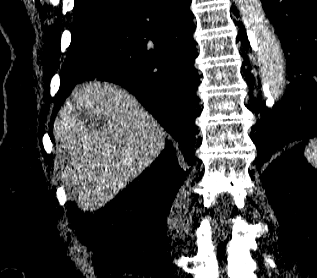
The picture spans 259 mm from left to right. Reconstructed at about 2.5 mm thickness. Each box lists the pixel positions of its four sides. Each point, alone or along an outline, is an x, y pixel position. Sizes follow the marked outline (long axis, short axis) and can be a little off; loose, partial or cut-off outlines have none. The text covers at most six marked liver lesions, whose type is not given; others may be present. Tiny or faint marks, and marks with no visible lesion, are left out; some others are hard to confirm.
CT abdomen, coronal reformatted image, liver window.
{"findings": "An ovoid hypoattenuating focal lesion is seen in the right liver lobe; it measures about 28 by 16 mm on this plane.", "appearance": "It measures about 55 HU against about 90 HU in the liver around it.", "position": "left=74, top=108, right=107, bottom=131.", "impression": "Ovoid hypoattenuating focal lesion in the right liver lobe, 2.8 cm on this plane."}